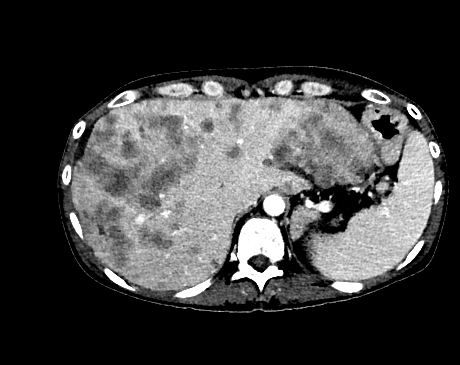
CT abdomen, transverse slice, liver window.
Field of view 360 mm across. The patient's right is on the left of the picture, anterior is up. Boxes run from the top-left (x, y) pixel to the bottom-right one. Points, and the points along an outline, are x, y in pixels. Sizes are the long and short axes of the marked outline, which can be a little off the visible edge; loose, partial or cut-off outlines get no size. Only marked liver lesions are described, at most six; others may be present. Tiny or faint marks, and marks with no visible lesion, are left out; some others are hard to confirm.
Findings: There are at least ten marked areas on this slice; they are parts of at least seven liver lesions. (1a) 9.1 x 7.5 cm hypoattenuating part mainly in the right lobe, within (82, 114) to (196, 211). (2) Large hypoattenuating lesion mainly in the left lobe, at (329, 152). (1b) Hypoattenuating part in the right lobe, toward the back, 5.4 x 3.1 cm overall, within (85, 201) to (132, 267). (1c) 2.8 x 1.4 cm hypoattenuating part in the right liver lobe, posteriorly, within (139, 228) to (172, 248). (3a) Oval hypoattenuating part, 1.7 x 1.0 cm, in the left liver lobe, within (227, 105) to (240, 126). (4) Rounded hypoattenuating lesion, 1.2 x 1.0 cm, in the liver, within (227, 146) to (239, 158). Part 1a measures about 80 HU against about 110 HU in the liver around it.
IMPRESSION: Multiple liver lesions in both lobes. All are hypoattenuating to the liver.